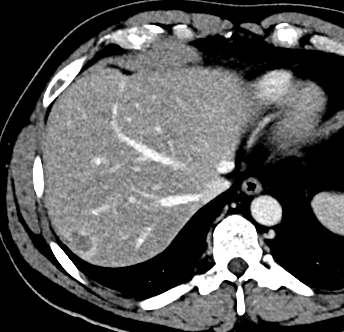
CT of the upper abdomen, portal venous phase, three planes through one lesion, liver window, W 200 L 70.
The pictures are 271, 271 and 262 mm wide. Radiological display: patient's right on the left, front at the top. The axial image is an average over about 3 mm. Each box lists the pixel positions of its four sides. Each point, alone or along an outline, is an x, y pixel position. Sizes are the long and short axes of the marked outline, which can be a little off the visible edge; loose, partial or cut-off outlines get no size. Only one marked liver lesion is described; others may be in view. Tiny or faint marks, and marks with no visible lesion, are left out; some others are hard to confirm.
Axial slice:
There is an ovoid hypoattenuating focal lesion in the right liver lobe, posteriorly, measuring about 1.9 x 1.4 cm. It measures about 65 HU against about 90 HU in the liver around it. Its outline runs through (73, 231) (77, 231) (89, 239) (91, 245) (87, 250) (77, 250) (72, 246) (71, 233).
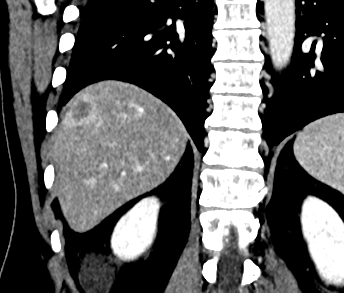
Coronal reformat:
1.7 x 1.5 cm. Its outline runs through (77, 100) (82, 100) (89, 104) (90, 109) (86, 116) (80, 118) (75, 118) (72, 116) (71, 106).
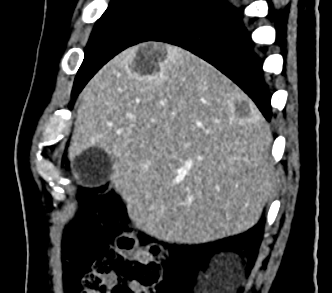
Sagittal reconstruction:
1.6 x 1.5 cm. Its edge follows (237, 100) (248, 101) (250, 105) (249, 116) (237, 117) (234, 114) (234, 104).
IMPRESSION: The lesion spans 17 mm transverse, 17 mm anteroposterior and 15 mm craniocaudal, volume about 2.1 mL.